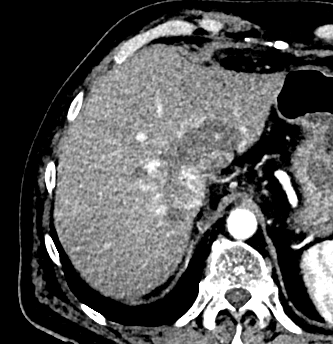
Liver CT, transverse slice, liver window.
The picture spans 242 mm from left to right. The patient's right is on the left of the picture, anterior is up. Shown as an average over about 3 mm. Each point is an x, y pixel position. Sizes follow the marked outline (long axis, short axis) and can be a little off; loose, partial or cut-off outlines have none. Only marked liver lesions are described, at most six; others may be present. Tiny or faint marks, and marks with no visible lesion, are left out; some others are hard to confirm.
On this image: One marked liver lesion appears as two separate parts on this slice. (1a) Large hypoattenuating part in the liver, at (200, 146). (1b) Round hypoattenuating part, 1.6 x 1.5 cm, in the right hepatic lobe, at (174, 214). Part 1a's attenuation is about 50 HU; the adjacent liver is about 75 HU. It may consist of adjoining lesions.